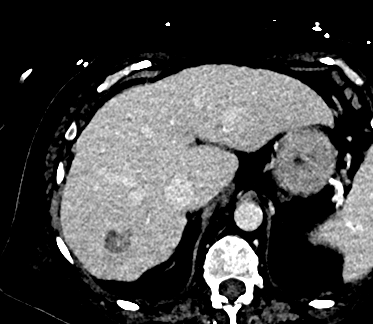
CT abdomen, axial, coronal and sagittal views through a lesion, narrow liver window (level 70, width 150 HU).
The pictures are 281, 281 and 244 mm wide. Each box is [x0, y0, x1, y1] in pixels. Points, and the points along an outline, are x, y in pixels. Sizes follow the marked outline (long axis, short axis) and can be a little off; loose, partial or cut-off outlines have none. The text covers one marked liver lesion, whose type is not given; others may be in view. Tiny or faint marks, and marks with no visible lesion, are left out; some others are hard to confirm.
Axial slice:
There is a round hypoattenuating lesion in the right liver lobe, posteriorly, measuring about 22 by 19 mm. It is hypoattenuating to the liver parenchyma by about 35 HU (60 versus 95 HU). Its edge follows 111,230 128,230 130,232 130,244 125,250 120,252 112,252 105,247 105,236 107,232.
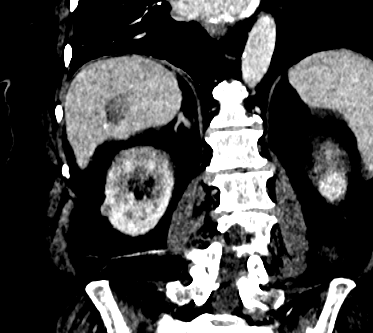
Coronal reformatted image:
26 by 18 mm. Its outline runs through 119,93 126,94 129,102 129,109 125,117 118,124 111,124 106,120 104,107 108,99 116,96.
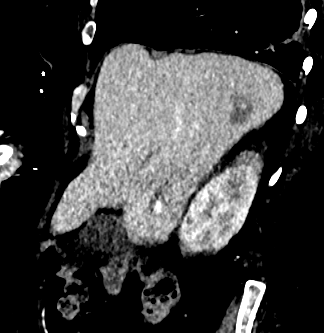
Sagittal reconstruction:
24 by 17 mm. Outline: 235,94 243,94 252,103 251,112 246,120 241,122 240,124 234,124 230,121 231,103 232,98.
Summary: The lesion has a longest axial diameter of 23 mm over all slices, spans 24 mm from top to bottom and holds about 4.3 mL.